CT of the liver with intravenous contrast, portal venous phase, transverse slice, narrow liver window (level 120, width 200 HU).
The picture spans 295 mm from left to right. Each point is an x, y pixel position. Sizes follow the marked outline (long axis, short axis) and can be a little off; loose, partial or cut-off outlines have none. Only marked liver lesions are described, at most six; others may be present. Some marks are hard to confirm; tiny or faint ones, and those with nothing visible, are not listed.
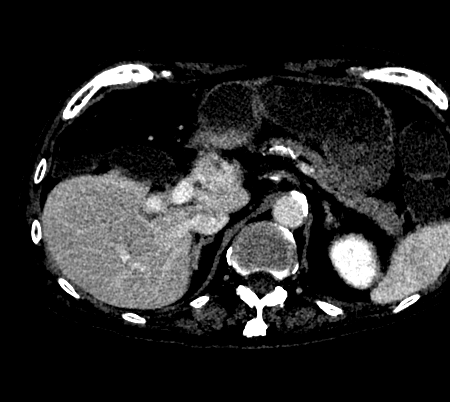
- Findings: This slice shows a slightly hyperattenuating lesion in the liver, subcapsular. It is larger on the slices above.
- Appearance: Its attenuation is about 145 HU; the adjacent liver is about 130 HU. It enhances unevenly, from about 110 to 170 HU.
- Position: (218, 180).
- Impression: Slightly hyperattenuating lesion in the liver.